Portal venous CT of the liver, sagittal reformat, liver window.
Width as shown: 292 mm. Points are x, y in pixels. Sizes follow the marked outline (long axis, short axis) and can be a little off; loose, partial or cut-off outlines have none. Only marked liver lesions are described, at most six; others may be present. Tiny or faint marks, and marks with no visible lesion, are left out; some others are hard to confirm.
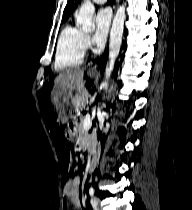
Description: There is a large lobulated hypoattenuating lesion in the left hepatic lobe. Its attenuation is about 70 HU; the adjacent liver is about 95 HU. It could be a cluster of lesions or two adjacent lesions that have merged. Location on the image: (62, 95).
Conclusion: Large lobulated hypoattenuating lesion in the left hepatic lobe.